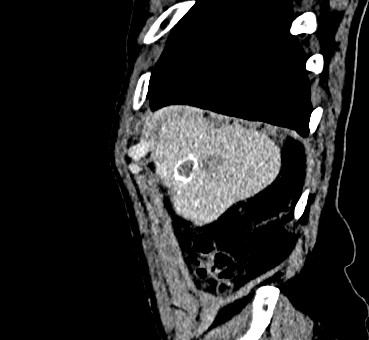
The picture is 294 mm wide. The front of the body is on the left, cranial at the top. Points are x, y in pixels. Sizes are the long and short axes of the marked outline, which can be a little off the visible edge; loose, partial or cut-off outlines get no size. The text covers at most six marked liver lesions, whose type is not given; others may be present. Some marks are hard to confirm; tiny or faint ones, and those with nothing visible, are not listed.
Abdominal CT, sagittal reformat, narrow liver window (level 50, width 160 HU).
Two focal liver lesions are marked on this plane. (1) Rounded hypoattenuating lesion, 18 by 15 mm, in the right hepatic lobe, at (212, 162). (2) Hypoattenuating lesion, in the right hepatic lobe, at (185, 169). Lesion 1's attenuation is about 55 HU; the adjacent liver is about 75 HU.